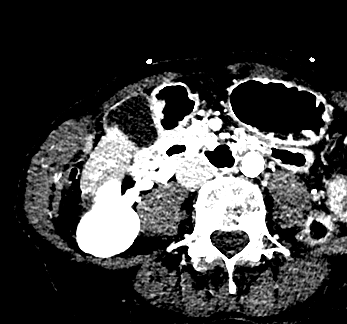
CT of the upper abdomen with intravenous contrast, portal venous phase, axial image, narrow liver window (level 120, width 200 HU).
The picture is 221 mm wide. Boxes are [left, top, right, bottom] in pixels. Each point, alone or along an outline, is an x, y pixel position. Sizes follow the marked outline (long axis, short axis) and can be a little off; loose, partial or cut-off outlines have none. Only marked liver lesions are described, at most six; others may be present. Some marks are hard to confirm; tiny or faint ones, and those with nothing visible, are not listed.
This slice shows a focal lesion in the right lobe, subcapsular. This slice passes near its lower end. It lies at (89, 199).